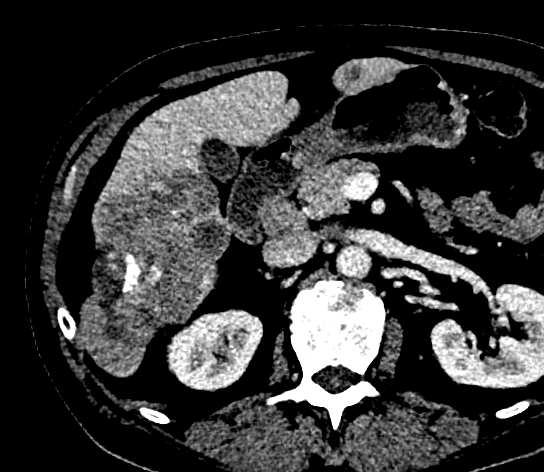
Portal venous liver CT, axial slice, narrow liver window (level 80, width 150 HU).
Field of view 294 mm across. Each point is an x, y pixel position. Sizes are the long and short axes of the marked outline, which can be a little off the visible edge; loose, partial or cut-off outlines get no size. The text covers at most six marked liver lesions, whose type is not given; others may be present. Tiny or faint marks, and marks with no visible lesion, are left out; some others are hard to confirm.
Findings: Two marked liver lesions are seen on this slice. (1) 118 x 70 mm hypoattenuating mass lesion in the right lobe, at (168, 223). (2) 9 mm hypoattenuating focal lesion in the left liver lobe, at (354, 71). Lesion 2 is too small to characterize. Lesion 1 is hypoattenuating to the liver parenchyma by about 35 HU (65 versus 100 HU). It enhances only in part, measuring from about 30 to 95 HU.
Conclusion: Two liver lesions in both lobes, the largest 11.8 cm on this slice.